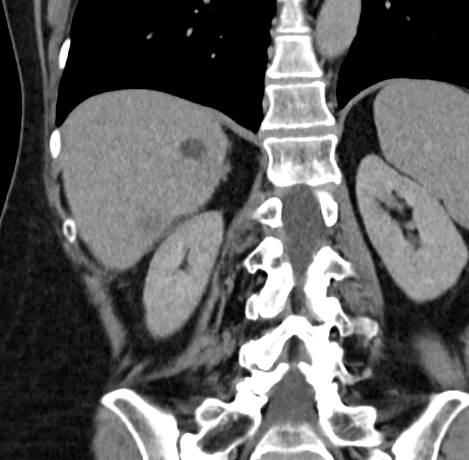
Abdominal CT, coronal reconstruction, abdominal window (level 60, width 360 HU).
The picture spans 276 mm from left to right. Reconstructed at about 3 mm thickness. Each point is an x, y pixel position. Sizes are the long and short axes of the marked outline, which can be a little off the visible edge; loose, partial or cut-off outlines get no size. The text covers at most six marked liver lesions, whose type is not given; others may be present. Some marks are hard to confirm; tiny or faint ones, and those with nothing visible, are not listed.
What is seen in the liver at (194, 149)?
Hypoattenuating focal lesion in the right lobe, about 1.6 x 1.3 cm. It measures about 15 HU against about 80 HU in the liver around it. It is well defined.
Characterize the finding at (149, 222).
Round hypoattenuating lesion in the right lobe, about 1.8 x 1.6 cm. Its attenuation is about 55 HU; the adjacent liver is about 80 HU.